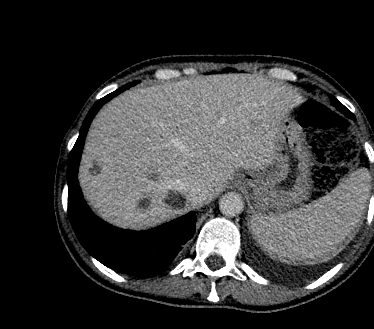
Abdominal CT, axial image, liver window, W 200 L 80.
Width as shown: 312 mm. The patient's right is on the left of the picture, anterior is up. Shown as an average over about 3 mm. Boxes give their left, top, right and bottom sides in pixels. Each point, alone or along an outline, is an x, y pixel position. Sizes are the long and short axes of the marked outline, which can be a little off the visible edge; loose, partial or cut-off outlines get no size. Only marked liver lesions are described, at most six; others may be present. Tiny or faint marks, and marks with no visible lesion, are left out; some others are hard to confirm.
Four focal liver lesions are marked on this slice. (1) 19 x 15 mm hypoattenuating lesion in the liver, within left=164, top=191, right=186, bottom=209. (2) Hypoattenuating focal lesion, 12 x 10 mm, in the right hepatic lobe, within left=138, top=197, right=151, bottom=209. (3) Round hypoattenuating lesion, 11 x 11 mm, in the right hepatic lobe, within left=88, top=162, right=100, bottom=174. (4) Hypoattenuating lesion, in the liver, at (152, 175). It is larger on the slices above. Lesion 1's attenuation is about 30 HU; the adjacent liver is about 95 HU. It is well circumscribed.